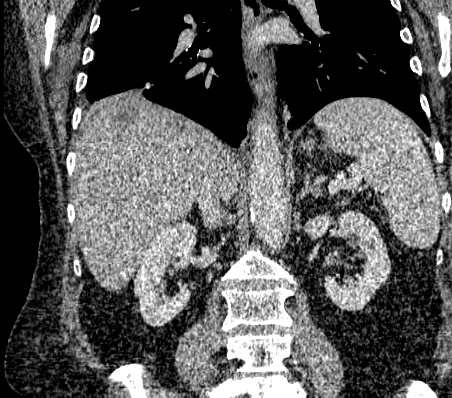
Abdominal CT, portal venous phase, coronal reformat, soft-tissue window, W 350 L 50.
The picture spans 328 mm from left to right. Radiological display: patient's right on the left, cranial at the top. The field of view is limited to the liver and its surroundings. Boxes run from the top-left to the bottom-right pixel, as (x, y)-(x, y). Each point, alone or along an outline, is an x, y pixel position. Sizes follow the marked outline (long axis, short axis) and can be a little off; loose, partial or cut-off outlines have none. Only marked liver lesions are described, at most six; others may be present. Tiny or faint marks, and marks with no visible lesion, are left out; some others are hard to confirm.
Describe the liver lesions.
This plane shows an oval poorly enhancing, hypoattenuating focal lesion in the right hepatic lobe, about 2.2 x 1.6 cm.
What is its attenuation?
It measures about 45 HU against about 80 HU in the liver around it.
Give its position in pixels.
Its bounding box is (108, 105)-(137, 126).